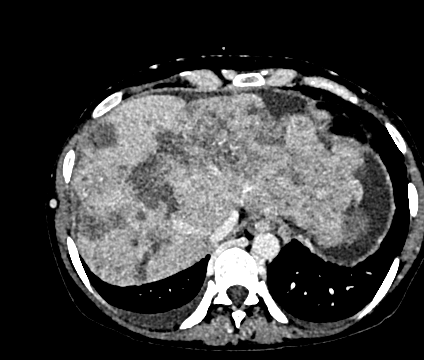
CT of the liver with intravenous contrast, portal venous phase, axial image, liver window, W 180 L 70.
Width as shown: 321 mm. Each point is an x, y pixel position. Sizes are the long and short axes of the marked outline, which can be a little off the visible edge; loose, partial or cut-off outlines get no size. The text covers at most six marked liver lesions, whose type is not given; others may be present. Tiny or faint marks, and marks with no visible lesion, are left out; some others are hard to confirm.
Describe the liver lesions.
This slice shows at least five marked areas, which belong to at least three liver lesions. (1a) Large hypoattenuating part, in the liver, at (208, 137). (2) Hypoattenuating, poorly enhancing focal lesion, 26 x 21 mm, in the right liver lobe, at (104, 135). (1b) Poorly enhancing, hypoattenuating part in the right lobe, posteriorly, at (140, 274). (1c) Mildly hypoattenuating part in the liver, at (282, 199). (3) Hypoattenuating lesion, 5 mm, in the right lobe, toward the back, at (134, 242). At this size, lesion 3 is too small to characterize.
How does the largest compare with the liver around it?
Part 1a's attenuation is about 70 HU; the adjacent liver is about 100 HU. It shows heterogeneous contrast enhancement, from about 40 to 100 HU. It could be a cluster of lesions or two adjacent lesions that have merged.